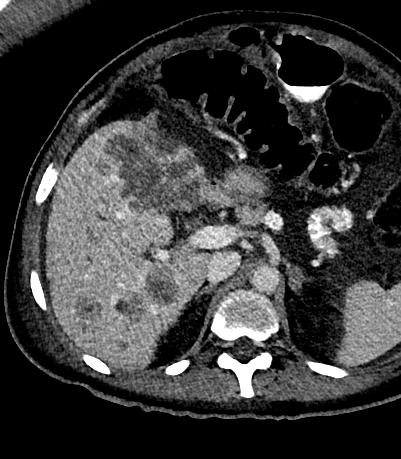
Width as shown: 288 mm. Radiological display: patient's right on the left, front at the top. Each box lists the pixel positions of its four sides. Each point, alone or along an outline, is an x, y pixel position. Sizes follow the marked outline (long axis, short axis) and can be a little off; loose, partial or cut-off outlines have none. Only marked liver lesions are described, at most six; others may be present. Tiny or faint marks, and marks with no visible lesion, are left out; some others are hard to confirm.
Portal venous abdominal CT, transverse slice, narrow liver window (level 90, width 200 HU).
This slice shows five marked areas, which belong to four liver lesions. (1a) Large hypoattenuating part in the liver, at (153, 179). It is larger on the slices above. (2) Hypoattenuating mass lesion, 4.7 x 2.6 cm overall, in the right lobe, toward the back, outline (157, 269) (162, 270) (174, 282) (177, 288) (175, 300) (167, 304) (150, 303) (147, 306) (146, 315) (142, 319) (138, 321) (129, 320) (115, 308) (116, 303) (130, 294) (144, 293) (146, 289) (147, 275). (3) Hypoattenuating focal lesion, 2.2 x 1.8 cm, in the right hepatic lobe, toward the back, within left=76, top=298, right=100, bottom=328. (1b) Hypoattenuating part, in the right liver lobe, toward the front, at (103, 166). It is larger on the slices above. (4) Hypoattenuating lesion, 0.6 cm, in the right hepatic lobe, toward the back, within left=120, top=342, right=127, bottom=348. At this size, lesion 4 is too small to characterize. Part 1a is hypoattenuating to the liver parenchyma by about 45 HU (60 versus 105 HU).